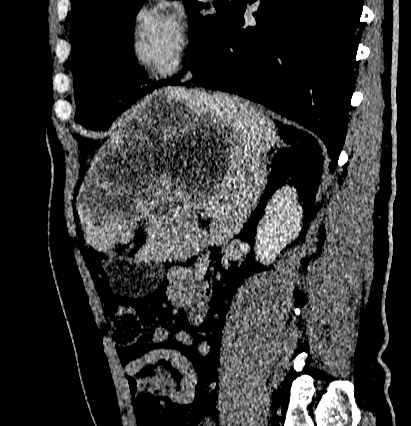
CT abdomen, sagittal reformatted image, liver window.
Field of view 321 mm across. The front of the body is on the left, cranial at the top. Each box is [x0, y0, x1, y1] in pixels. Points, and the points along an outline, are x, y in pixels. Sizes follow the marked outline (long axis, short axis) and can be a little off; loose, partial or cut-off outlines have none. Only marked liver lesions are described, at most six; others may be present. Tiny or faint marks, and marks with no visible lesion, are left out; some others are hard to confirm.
Description: This plane shows two marked areas that join into one lesion outside it. (1a) Large lobulated hypoattenuating part, in the liver, at (166, 144). (1b) Lobulated hypoattenuating part in the liver, at (165, 209). Part 1a is hypoattenuating to the liver parenchyma by about 35 HU (40 versus 75 HU). It could be a cluster of lesions or two adjacent lesions that have merged.